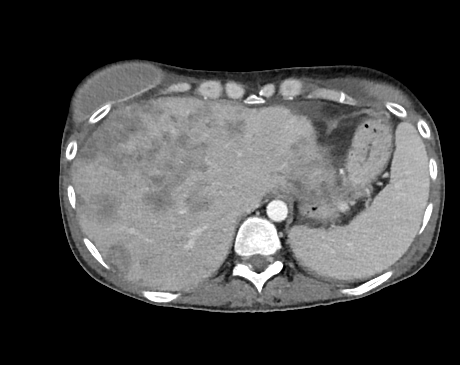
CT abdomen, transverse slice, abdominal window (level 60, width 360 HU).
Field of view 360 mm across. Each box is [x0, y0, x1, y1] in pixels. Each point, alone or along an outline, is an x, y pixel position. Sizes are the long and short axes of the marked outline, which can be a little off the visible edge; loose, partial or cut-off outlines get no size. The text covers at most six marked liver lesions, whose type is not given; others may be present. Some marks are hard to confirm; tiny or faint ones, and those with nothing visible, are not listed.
{"findings": "There are at least six marked areas on this slice; they are parts of at least four liver lesions. (1a) Large hypoattenuating part, mostly in the right hepatic lobe, at (165, 154). (1b) 25 by 25 mm round hypoattenuating part in the right liver lobe, outline 97,194 108,194 115,196 119,199 119,206 116,216 112,221 108,223 98,222 92,216 89,210 90,201 92,197. (2) Hypoattenuating focal lesion, 28 by 21 mm, mainly in the right lobe, outline 198,180 205,180 208,183 208,190 212,197 212,203 205,210 191,212 185,204 185,199 188,194 189,187. (3) Heterogeneous lesion, mainly in the left lobe, at (310, 161). It is larger on the slices below. (1c) 24 by 18 mm ovoid hypoattenuating part in the right lobe, posteriorly, outline 118,243 122,244 126,248 131,260 129,268 124,272 121,271 106,258 106,253 108,249 112,245. (4) 18 by 17 mm round hypoattenuating lesion in the left hepatic lobe, outline 234,117 238,117 243,120 244,130 242,134 232,137 226,133 223,128 223,123 226,120.", "appearance": "Part 1a's attenuation is about 75 HU; the adjacent liver is about 105 HU. It may consist of adjoining lesions.", "impression": "Multiple liver lesions in both lobes."}